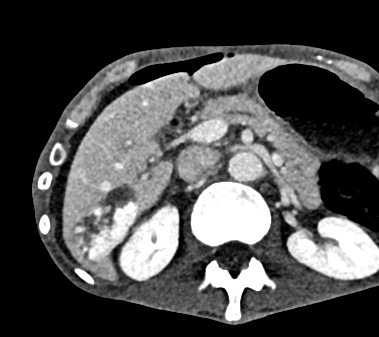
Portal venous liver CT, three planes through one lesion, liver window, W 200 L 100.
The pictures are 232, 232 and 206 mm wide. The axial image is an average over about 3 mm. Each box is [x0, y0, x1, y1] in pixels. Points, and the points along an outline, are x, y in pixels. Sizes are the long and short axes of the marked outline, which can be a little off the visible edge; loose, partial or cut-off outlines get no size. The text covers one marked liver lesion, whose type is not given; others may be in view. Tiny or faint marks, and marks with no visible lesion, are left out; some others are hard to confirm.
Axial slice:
Lesion with heterogeneous contrast enhancement in the right liver lobe, posteriorly, about 50 by 32 mm. It ranges from about 45 to 200 HU. Its outline runs through 106,183 116,183 123,189 130,189 134,195 133,198 139,205 139,213 133,221 125,238 114,251 101,261 91,261 85,256 77,243 77,237 74,233 74,219 81,212 99,202 102,197 102,187.
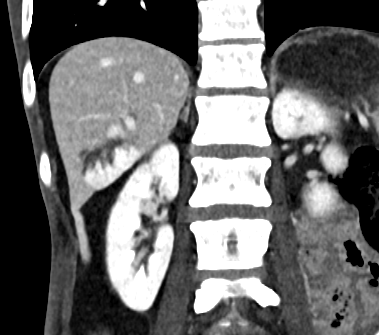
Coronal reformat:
Position: (102, 166).
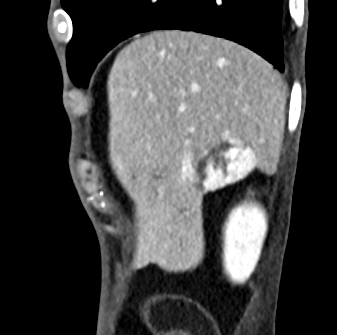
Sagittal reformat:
Position: (229, 163).
Conclusion: Lesion with heterogeneous contrast enhancement in the right liver lobe.